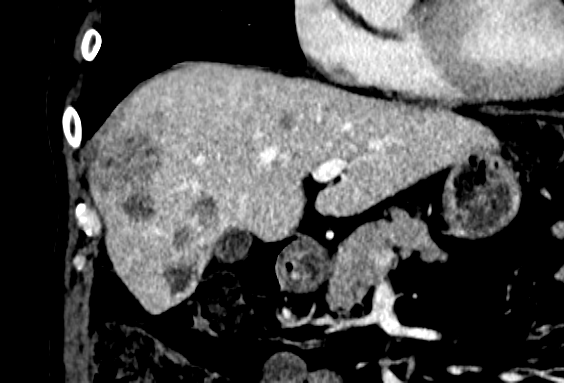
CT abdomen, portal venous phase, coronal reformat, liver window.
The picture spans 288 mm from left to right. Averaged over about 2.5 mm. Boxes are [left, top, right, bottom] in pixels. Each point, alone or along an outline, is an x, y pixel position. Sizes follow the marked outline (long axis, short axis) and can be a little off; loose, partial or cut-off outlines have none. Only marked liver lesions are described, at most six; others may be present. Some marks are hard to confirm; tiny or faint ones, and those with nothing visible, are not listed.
- Findings: This plane shows five marked areas, which belong to two liver lesions. (1a) Lobulated hypoattenuating part in the right hepatic lobe, 50 x 40 mm overall, within [89, 131, 160, 222]. (1b) 20 x 15 mm poorly enhancing, hypoattenuating part in the right liver lobe, within [163, 262, 199, 292]. (1c) Hypoattenuating part, in the right liver lobe, at (205, 206). (1d) 12 x 10 mm hypoattenuating part in the right hepatic lobe, within [174, 227, 194, 247]. (2) 8 mm hypoattenuating lesion in the liver, within [279, 115, 293, 128]. Lesion 2 is too small to characterize.
- Appearance: Part 1a's attenuation is about 75 HU; the adjacent liver is about 100 HU. It may consist of adjoining lesions.
- Impression: Multiple liver lesions, up to 5.0 cm here. All are hypoattenuating to the liver.